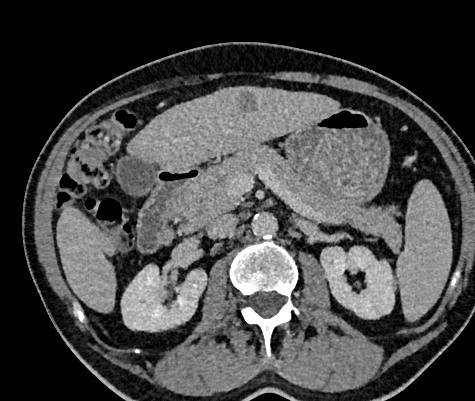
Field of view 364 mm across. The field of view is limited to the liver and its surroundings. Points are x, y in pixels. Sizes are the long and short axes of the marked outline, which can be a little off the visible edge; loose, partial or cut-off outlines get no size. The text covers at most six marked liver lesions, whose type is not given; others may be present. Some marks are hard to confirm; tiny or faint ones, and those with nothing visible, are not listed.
CT of the liver, portal venous phase, axial slice, soft-tissue window.
There is an ovoid poorly enhancing, hypoattenuating lesion in the left hepatic lobe, measuring about 18 x 14 mm. It measures about 50 HU against about 95 HU in the liver around it.